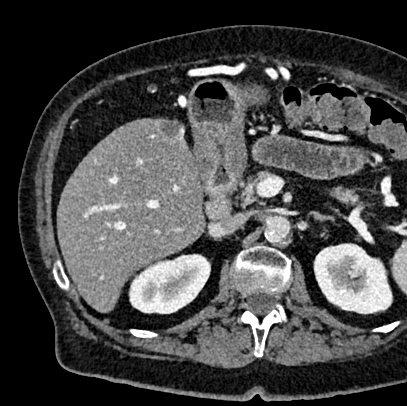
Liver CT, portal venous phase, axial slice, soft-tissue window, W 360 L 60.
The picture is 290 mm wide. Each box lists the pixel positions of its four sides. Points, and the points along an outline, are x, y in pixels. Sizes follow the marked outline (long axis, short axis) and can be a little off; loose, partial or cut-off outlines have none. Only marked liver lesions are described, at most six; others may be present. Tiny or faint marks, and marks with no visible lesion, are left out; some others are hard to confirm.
Findings: Hypoattenuating lesion in the liver, about 14 x 13 mm. Its attenuation is about 35 HU; the adjacent liver is about 75 HU. Its bounding box is left=161, top=119, right=179, bottom=136.
Impression: Hypoattenuating lesion in the liver, 1.4 cm on this slice.